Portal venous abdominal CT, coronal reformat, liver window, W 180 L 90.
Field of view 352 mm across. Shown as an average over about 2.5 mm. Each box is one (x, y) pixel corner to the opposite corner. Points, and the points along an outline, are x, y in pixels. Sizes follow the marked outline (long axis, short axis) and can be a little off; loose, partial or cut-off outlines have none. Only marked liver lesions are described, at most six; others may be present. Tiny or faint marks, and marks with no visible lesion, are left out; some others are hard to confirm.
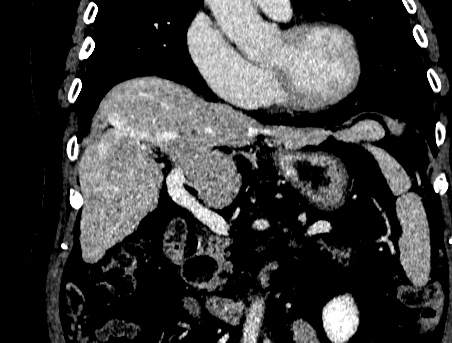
Description: Mildly hypoattenuating lesion in the right hepatic lobe, about 30 x 23 mm. Its attenuation is about 95 HU; the adjacent liver is about 110 HU. Its outline runs through 126,136 131,137 136,142 138,148 137,156 134,160 133,165 127,170 112,170 106,162 107,151 114,142 120,139 121,137.
Conclusion: Mildly hypoattenuating lesion in the right hepatic lobe, up to 3.0 cm here.